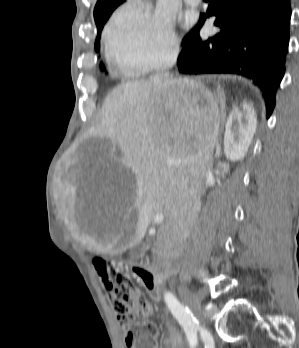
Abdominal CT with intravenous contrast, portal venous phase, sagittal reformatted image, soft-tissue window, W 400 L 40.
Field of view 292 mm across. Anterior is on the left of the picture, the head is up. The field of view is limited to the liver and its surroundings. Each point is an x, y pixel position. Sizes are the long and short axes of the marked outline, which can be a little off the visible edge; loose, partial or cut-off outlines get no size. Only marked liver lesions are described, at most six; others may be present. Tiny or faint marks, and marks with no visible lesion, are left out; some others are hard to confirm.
On this image: This plane shows two marked liver lesions. (1) Large hypoattenuating mass lesion, in the liver, at (99, 190). (2) Hypoattenuating mass lesion, 75 x 70 mm, in the liver, at (180, 116). Lesion 1 is hypoattenuating to the liver parenchyma by about 60 HU (40 versus 100 HU). It is partially enhancing, ranging from about 25 to 95 HU.
Conclusion: Multiple liver lesions.